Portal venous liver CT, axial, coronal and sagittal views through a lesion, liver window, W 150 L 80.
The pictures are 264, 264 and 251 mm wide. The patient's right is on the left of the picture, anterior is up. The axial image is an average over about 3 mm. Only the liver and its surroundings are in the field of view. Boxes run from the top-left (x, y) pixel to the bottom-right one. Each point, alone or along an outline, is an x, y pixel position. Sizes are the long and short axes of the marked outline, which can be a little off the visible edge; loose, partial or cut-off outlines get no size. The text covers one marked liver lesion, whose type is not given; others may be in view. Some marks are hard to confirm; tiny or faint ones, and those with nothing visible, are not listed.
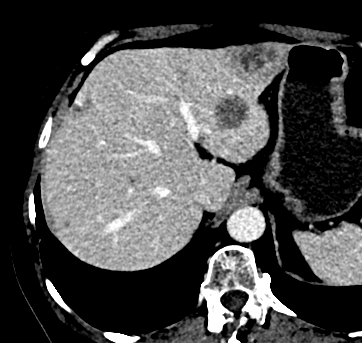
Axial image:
Rounded hypoattenuating, poorly enhancing lesion in the left lobe, about 2.7 x 2.3 cm. Its attenuation is about 60 HU; the adjacent liver is about 105 HU. Its outline runs through 234,96 239,97 246,103 248,107 247,116 236,128 221,128 217,123 215,116 215,107 222,99.
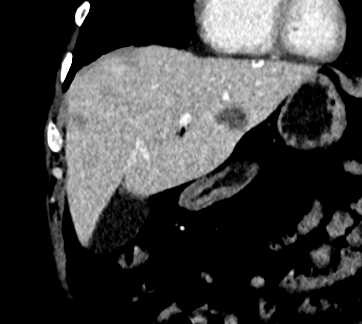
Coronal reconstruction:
2.5 x 1.9 cm. Outline: 230,105 235,105 236,107 242,108 247,116 248,124 244,129 228,130 223,128 216,122 215,115 217,112 222,108 229,107.
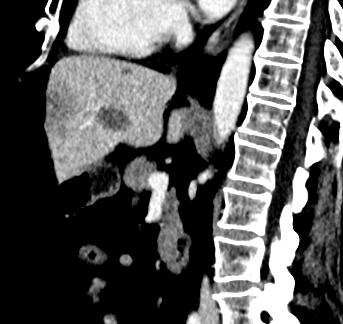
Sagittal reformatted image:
2.6 x 1.8 cm. Its edge follows 108,105 113,105 114,107 119,108 120,110 125,112 130,122 126,129 106,129 97,121 98,112 102,107 107,107.
Summary: The lesion has a longest axial diameter of 27 mm over all slices, spans 20 mm from top to bottom and holds about 6 mL.